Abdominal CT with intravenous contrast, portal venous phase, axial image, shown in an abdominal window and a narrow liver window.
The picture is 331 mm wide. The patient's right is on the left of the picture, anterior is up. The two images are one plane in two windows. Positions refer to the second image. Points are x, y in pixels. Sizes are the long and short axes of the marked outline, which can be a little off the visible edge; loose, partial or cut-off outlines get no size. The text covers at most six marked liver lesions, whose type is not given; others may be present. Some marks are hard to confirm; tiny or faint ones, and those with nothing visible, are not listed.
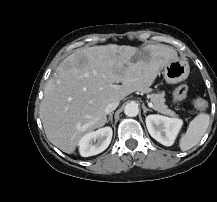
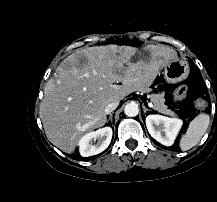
Description: This slice shows two marked liver lesions. (1) Large hypoattenuating lesion mainly in the left lobe, at (142, 54). (2) Hypoattenuating lesion, 41 by 25 mm, mainly in the right lobe, at (80, 61). Lesion 1's attenuation is about 75 HU; the adjacent liver is about 95 HU. It may consist of adjoining lesions.
IMPRESSION: Two liver lesions in both lobes on this slice.